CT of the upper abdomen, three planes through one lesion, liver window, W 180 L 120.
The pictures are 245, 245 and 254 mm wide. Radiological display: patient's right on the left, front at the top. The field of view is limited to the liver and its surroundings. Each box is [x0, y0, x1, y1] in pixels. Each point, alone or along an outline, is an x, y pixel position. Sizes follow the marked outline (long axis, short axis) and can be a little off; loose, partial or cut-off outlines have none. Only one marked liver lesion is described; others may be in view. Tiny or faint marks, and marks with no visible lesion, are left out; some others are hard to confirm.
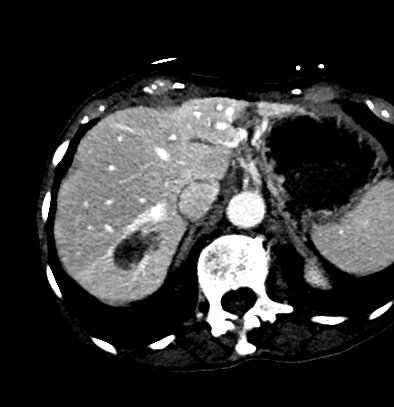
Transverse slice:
Oval hypoattenuating lesion in the left liver lobe, about 18 x 10 mm. Its attenuation is about 85 HU; the adjacent liver is about 155 HU. It is well defined. Position: [232, 106, 256, 127].
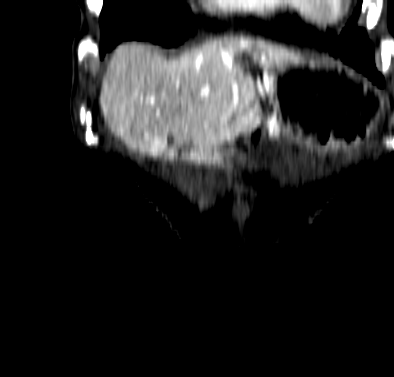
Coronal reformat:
Position: (244, 63).
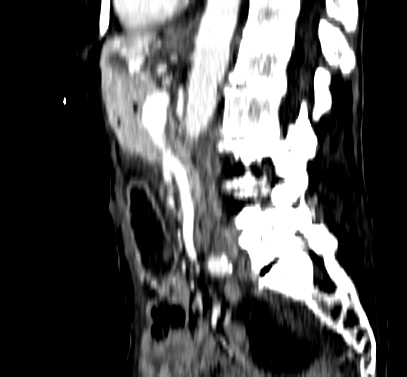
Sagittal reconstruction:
14 x 11 mm. It lies within [109, 52, 127, 71].
Impression: Oval hypoattenuating lesion in the left liver lobe.